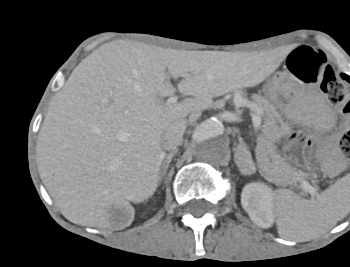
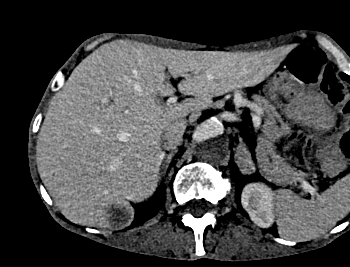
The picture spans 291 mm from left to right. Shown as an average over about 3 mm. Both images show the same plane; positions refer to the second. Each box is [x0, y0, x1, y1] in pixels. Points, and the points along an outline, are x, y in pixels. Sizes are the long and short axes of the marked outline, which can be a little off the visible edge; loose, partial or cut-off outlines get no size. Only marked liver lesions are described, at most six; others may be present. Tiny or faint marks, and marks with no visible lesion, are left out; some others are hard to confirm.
CT abdomen, axial image, soft-tissue window, then liver window.
This slice shows a hypoattenuating focal lesion in the right lobe, posteriorly, about 2.2 x 1.9 cm. Its attenuation is about 50 HU; the adjacent liver is about 90 HU. Its outline runs through 110,205 121,206 129,211 130,218 124,225 119,227 113,227 110,225 106,216 106,208.